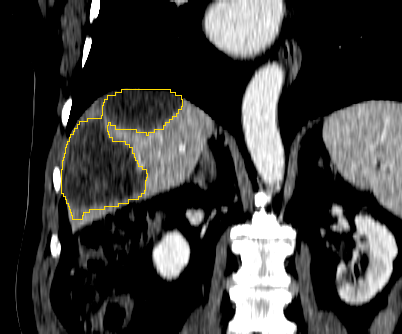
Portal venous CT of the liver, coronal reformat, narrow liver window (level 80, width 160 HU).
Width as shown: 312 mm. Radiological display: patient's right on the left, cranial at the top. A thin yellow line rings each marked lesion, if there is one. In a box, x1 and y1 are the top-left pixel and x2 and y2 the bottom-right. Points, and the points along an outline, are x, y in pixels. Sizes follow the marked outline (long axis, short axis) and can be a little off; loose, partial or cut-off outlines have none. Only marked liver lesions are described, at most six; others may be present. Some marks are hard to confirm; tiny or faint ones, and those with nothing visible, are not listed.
This plane shows a hypoattenuating lesion in the right liver lobe, subcapsular, about 12.6 x 7.1 cm overall. It is hypoattenuating to the liver parenchyma by about 55 HU (30 versus 85 HU). It may consist of adjoining lesions.